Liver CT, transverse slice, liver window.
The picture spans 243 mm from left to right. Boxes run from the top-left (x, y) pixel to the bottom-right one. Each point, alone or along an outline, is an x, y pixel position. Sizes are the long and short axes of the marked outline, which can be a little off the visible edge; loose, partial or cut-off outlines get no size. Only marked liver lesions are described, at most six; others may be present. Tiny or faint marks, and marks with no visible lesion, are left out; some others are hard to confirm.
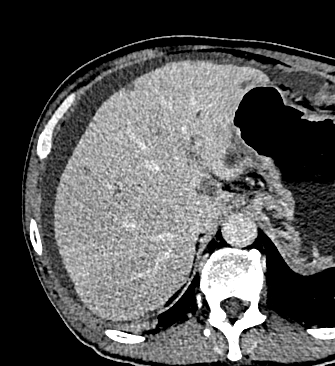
- Findings: Four marked liver lesions are seen on this slice. (1) Rounded hypoattenuating focal lesion, 17 by 14 mm, in the liver, outline 204,178 212,178 216,181 218,189 214,195 210,196 204,193 197,192 196,188. (2) Hypoattenuating focal lesion, 14 by 13 mm, in the left lobe, outline 228,149 232,149 238,152 241,157 238,164 233,167 228,167 223,162 224,155. (3) 8 by 6 mm hypoattenuating lesion in the liver, outline 129,83 133,83 134,88 127,91 124,87. (4) 5 mm hypoattenuating lesion in the left liver lobe, within (241, 82) to (246, 87). At this size, lesions 3 and 4 are too small to characterize.
- Appearance: Lesion 1 measures about 40 HU against about 75 HU in the liver around it.
- Impression: Multiple liver lesions, up to 1.7 cm here. All are hypoattenuating to the liver.